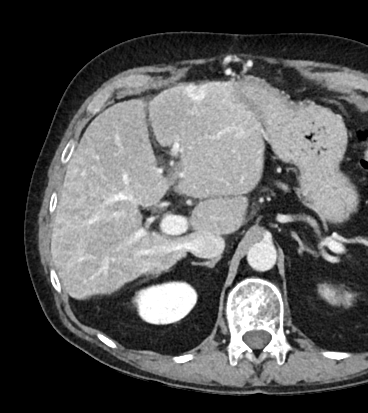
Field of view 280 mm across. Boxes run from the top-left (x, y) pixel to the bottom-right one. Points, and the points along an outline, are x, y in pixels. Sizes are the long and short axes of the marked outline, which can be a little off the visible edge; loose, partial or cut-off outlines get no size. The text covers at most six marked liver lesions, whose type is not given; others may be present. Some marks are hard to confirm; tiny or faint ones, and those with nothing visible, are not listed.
Portal venous liver CT, axial slice, soft-tissue window.
A hyperattenuating focal lesion is seen in the left liver lobe. It measures about 165 HU against about 125 HU in the liver around it. Location on the image: (195, 91).